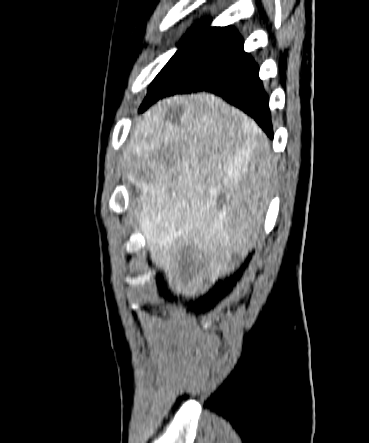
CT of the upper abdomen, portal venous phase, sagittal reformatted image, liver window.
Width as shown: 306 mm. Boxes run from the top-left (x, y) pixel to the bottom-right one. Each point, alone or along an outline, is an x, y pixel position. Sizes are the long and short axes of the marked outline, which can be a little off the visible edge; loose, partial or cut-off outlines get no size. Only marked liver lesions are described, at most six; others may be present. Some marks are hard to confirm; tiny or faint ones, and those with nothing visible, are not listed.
This plane shows four marked areas, which belong to three liver lesions. (1a) Large nearly isoattenuating part in the right liver lobe, at (193, 145). (2) 43 by 34 mm hypoattenuating mass in the right lobe, within (168, 239) to (208, 288). (1b) Large part in the right hepatic lobe, at (218, 196). (3) Ovoid hypoattenuating, poorly enhancing lesion, 12 by 9 mm, in the right liver lobe, subcapsular, within (231, 253) to (241, 266).